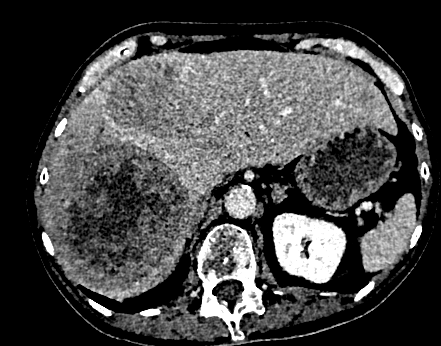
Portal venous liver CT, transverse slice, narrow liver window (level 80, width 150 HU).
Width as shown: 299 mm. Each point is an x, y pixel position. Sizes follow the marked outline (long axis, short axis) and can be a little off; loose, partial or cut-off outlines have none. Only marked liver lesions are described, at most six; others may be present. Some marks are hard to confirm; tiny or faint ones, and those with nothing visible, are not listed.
Description: There are four marked areas on this slice; they are parts of three liver lesions. (1a) Rounded hypoattenuating part, 102 x 92 mm, mostly in the right hepatic lobe, at (122, 211). (1b) Large hypoattenuating part in the liver, at (147, 100). (2) Hypoattenuating lesion, in the left hepatic lobe, at (366, 97). (3) Hypoattenuating lesion in the left liver lobe, at (215, 143). Part 1a measures about 50 HU against about 85 HU in the liver around it. It is partially enhancing, ranging from about 15 to 75 HU.
IMPRESSION: Multiple liver lesions in both lobes. All are hypoattenuating to the liver.